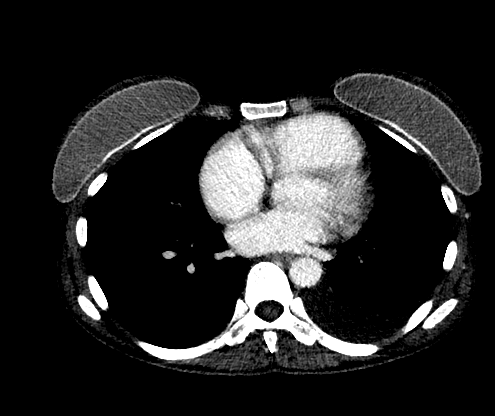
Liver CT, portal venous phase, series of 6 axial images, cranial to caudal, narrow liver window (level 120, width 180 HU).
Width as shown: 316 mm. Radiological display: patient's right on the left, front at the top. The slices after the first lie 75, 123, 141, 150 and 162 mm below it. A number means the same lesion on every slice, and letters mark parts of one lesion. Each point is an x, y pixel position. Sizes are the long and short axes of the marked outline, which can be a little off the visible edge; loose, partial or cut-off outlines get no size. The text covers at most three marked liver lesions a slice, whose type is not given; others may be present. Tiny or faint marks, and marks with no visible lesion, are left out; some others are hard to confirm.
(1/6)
No marked lesion here.
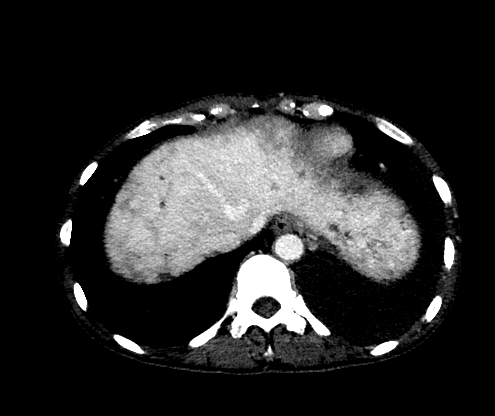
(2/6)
At least two marked liver lesions are seen on this slice. (1) Hypoattenuating lesion, 6 mm, in the liver, at (333, 227). (2) Hypoattenuating lesion, 3 mm, in the liver, at (274, 186). Both are too small to characterize.
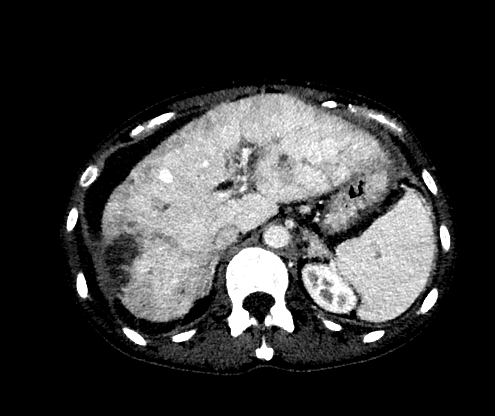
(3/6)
Two marked liver lesions are seen on this slice. (3) Hypoattenuating lesion, in the right lobe, at (118, 255). (4) Hypoattenuating lesion, 19 x 14 mm, in the liver, at (284, 167). Lesion 3 is hypoattenuating to the liver parenchyma by about 85 HU (65 versus 150 HU). It enhances unevenly, from about 40 to 115 HU.
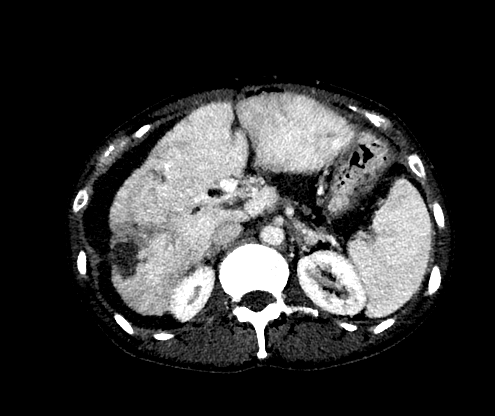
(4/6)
(3) Hypoattenuating mass lesion in the right liver lobe. It measures about 65 HU against about 155 HU in the liver around it. It shows heterogeneous contrast enhancement, from about 45 to 120 HU. Location on the image: (124, 256).
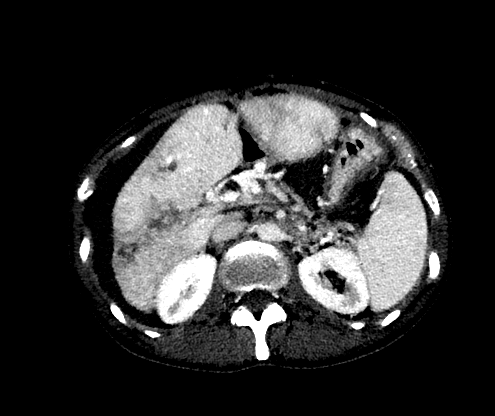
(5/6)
Three focal liver lesions are marked on this slice. (5) Hypoattenuating focal lesion, in the right liver lobe, at (167, 215). (3) Hypoattenuating lesion, in the right hepatic lobe, at (126, 252). This slice passes near its lower end. (6) Hypoattenuating lesion in the liver, at (172, 167). Lesion 5 is hypoattenuating to the liver parenchyma by about 45 HU (115 versus 160 HU).
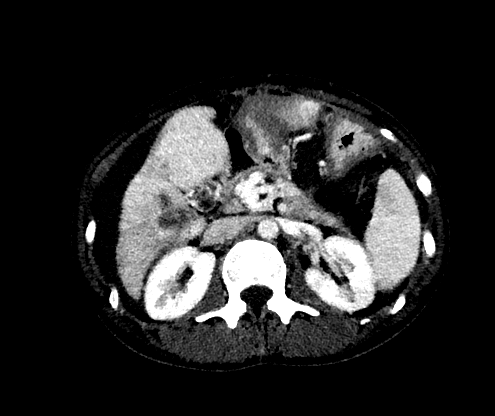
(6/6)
(5) Hypoattenuating lesion in the right lobe, about 28 x 19 mm. Its attenuation is about 90 HU; the adjacent liver is about 155 HU. It enhances unevenly, from about 65 to 130 HU.
IMPRESSION: Six marked liver lesions are seen on these slices.